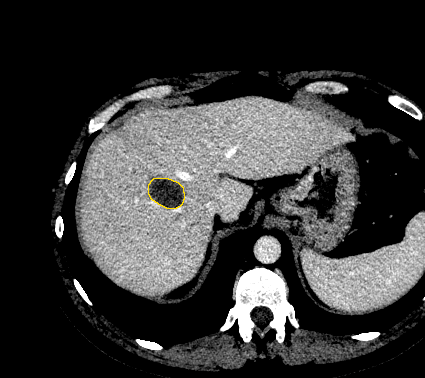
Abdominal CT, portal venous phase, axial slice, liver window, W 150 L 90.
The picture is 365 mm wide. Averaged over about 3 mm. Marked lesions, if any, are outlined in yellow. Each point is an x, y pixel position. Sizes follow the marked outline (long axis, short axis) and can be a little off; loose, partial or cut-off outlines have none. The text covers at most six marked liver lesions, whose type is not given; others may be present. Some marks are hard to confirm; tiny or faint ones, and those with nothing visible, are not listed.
This slice shows an ovoid poorly enhancing, hypoattenuating mass lesion mostly in the right hepatic lobe, about 32 x 23 mm. Its attenuation is about 40 HU; the adjacent liver is about 110 HU.